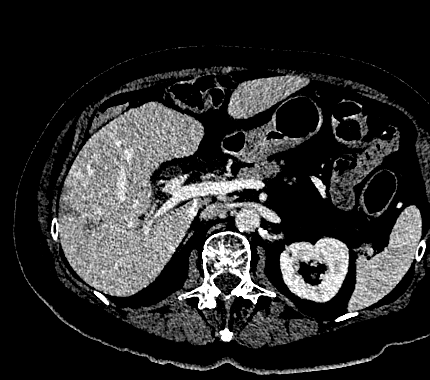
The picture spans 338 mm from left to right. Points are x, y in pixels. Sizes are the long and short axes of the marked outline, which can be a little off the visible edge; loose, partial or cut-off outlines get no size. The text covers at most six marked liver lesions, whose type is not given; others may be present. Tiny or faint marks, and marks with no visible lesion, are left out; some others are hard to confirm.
Liver CT, portal venous phase, axial slice, narrow liver window (level 90, width 180 HU).
On this image: An oval hypoattenuating lesion is seen in the right liver lobe. This slice passes near its lower end. It is hypoattenuating to the liver parenchyma by about 35 HU (70 versus 105 HU). It lies at (66, 209).
Summary: Oval hypoattenuating lesion in the right liver lobe.